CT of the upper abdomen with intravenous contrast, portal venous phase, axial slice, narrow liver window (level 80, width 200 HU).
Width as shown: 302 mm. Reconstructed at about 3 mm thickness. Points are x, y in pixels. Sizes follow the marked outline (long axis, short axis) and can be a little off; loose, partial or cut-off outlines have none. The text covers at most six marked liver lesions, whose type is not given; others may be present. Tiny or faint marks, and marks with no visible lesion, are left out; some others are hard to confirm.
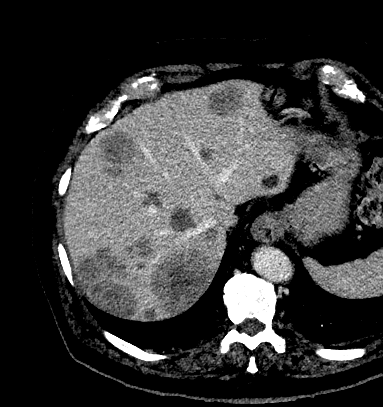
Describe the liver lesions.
This slice shows ten marked areas, which belong to seven liver lesions. (1a) Oval hypoattenuating, poorly enhancing part, 5.9 x 4.2 cm, mostly in the right hepatic lobe, subcapsular, at (177, 280). (1b) Poorly enhancing, hypoattenuating part, 6.0 x 4.0 cm, in the right lobe, toward the back, subcapsular, at (111, 282). (2) 3.8 x 3.1 cm hypoattenuating lesion in the right lobe, anteriorly, at (117, 149). (3) Hypoattenuating, poorly enhancing mass, 3.0 x 2.3 cm, in the left lobe, at (227, 100). (4) 2.1 x 2.0 cm hypoattenuating, poorly enhancing lesion in the liver, at (181, 219). (1c) Ovoid hypoattenuating part, 2.1 x 1.6 cm, in the right liver lobe, at (142, 247).
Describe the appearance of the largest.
Part 1a measures about 55 HU against about 95 HU in the liver around it.